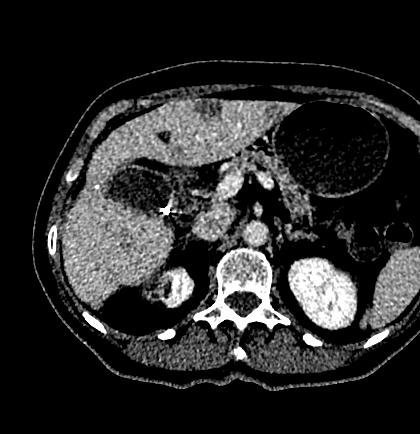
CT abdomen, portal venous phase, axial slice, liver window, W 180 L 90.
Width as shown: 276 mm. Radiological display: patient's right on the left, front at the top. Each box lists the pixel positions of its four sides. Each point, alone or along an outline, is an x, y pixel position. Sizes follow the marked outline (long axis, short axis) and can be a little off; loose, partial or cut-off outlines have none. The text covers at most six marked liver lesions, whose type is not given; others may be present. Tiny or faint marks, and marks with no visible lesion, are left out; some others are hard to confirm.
On this image: This slice shows an ovoid hypoattenuating, poorly enhancing lesion in the left liver lobe, about 19 x 14 mm. It measures about 55 HU against about 105 HU in the liver around it. Its edge follows (202, 100) (216, 101) (221, 107) (220, 116) (218, 118) (207, 120) (199, 117) (193, 109) (194, 105).
Summary: Ovoid hypoattenuating, poorly enhancing lesion in the left liver lobe, 1.9 cm on this slice.